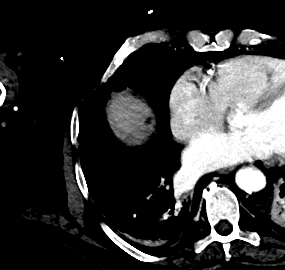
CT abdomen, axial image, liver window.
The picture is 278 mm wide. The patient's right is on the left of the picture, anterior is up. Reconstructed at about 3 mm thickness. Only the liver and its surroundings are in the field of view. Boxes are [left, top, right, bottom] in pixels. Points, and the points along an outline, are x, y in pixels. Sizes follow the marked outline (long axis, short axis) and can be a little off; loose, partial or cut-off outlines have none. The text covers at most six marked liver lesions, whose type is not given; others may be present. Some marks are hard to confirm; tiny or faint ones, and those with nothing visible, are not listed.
This slice shows an ovoid hypoattenuating focal lesion in the right liver lobe, about 10 by 7 mm. Its attenuation is about 35 HU; the adjacent liver is about 90 HU. It lies within [144, 116, 152, 124].